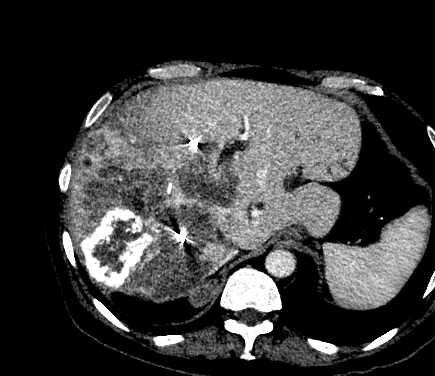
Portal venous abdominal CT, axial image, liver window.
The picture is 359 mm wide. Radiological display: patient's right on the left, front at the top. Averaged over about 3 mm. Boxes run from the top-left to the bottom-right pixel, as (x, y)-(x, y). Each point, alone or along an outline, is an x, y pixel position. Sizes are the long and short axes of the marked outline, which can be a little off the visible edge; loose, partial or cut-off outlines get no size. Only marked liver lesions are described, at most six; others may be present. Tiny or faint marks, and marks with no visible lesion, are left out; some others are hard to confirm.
Description: Large lobulated heterogeneous mass mainly in the right lobe, abutting the liver capsule. It could be a cluster of lesions or two adjacent lesions that have merged. It contains markedly hyperattenuating material (over 500 HU) at (98, 273). It lies at (138, 233).
Summary: Large lobulated heterogeneous mass mainly in the right lobe on this slice.